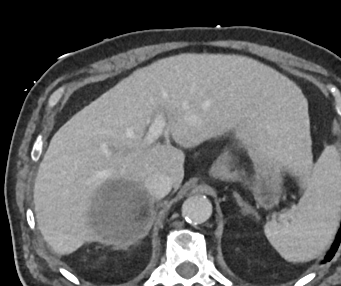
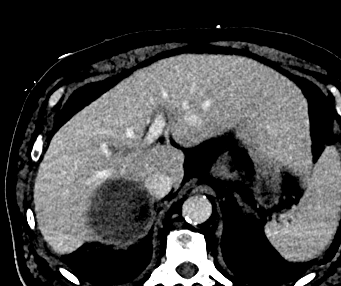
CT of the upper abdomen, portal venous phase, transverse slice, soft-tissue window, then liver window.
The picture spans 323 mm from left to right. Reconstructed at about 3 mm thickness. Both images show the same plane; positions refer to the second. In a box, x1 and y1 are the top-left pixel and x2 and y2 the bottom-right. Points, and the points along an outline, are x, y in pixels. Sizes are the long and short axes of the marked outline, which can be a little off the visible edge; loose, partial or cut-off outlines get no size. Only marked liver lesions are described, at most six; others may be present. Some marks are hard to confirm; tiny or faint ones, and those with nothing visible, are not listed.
Findings: This slice shows a poorly enhancing, hypoattenuating mass lesion mainly in the right lobe, about 67 x 63 mm. It measures about 35 HU against about 95 HU in the liver around it. Its bounding box is x1=86 y1=178 x2=152 y2=243.
Summary: Poorly enhancing, hypoattenuating mass lesion mainly in the right lobe, up to 6.7 cm here.